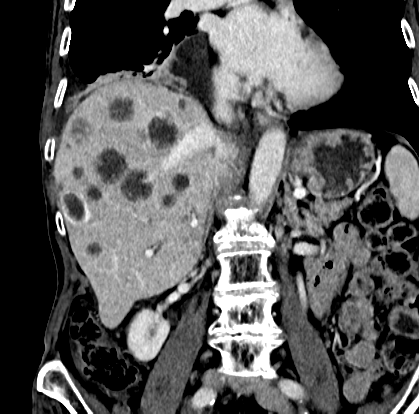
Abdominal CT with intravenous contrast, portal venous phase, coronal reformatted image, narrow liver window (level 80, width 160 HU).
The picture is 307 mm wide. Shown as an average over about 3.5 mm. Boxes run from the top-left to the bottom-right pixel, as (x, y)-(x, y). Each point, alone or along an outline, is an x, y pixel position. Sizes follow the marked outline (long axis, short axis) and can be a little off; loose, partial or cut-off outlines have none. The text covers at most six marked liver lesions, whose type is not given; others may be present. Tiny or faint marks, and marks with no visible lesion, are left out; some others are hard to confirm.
{"findings": "There are ten marked areas on this plane; they are parts of four liver lesions. (1a) Hypoattenuating, poorly enhancing part, 5.0 x 3.4 cm overall, in the right hepatic lobe, within (85, 149)-(152, 201). (1b) Round poorly enhancing, hypoattenuating part, 2.6 x 2.4 cm, in the right lobe, within (146, 115)-(178, 149). (1c) 2.0 x 1.9 cm poorly enhancing, hypoattenuating part in the right liver lobe, within (108, 98)-(132, 121). (1d) 2.1 x 1.4 cm oval hypoattenuating part in the right liver lobe, within (64, 195)-(84, 219). (2a) 1.5 x 1.3 cm round hypoattenuating part in the right hepatic lobe, within (172, 173)-(188, 192). (2b) 1.1 x 1.0 cm round hypoattenuating, poorly enhancing part in the right liver lobe, within (162, 194)-(175, 207).", "appearance": "Part 1a measures about 40 HU against about 100 HU in the liver around it. Its outline is notched, as when neighboring lesions touch.", "impression": "Multiple liver lesions, up to 5.0 cm here. All are hypoattenuating to the liver."}